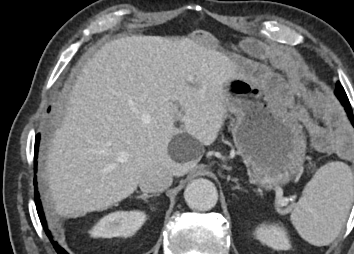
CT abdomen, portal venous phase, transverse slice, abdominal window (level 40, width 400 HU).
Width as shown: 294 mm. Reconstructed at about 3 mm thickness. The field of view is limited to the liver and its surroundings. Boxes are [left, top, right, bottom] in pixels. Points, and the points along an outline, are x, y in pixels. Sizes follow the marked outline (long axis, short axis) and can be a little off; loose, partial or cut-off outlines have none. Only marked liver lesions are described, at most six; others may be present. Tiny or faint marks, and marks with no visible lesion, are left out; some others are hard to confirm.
Description: This slice shows a round hypoattenuating focal lesion in the liver, about 2.8 x 2.4 cm. It is hypoattenuating to the liver parenchyma by about 95 HU (10 versus 105 HU). It is well defined. Its bounding box is [168, 133, 201, 162].
Impression: Round hypoattenuating focal lesion in the liver, 2.8 cm on this slice.